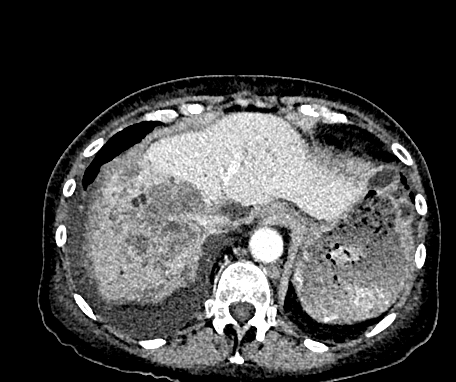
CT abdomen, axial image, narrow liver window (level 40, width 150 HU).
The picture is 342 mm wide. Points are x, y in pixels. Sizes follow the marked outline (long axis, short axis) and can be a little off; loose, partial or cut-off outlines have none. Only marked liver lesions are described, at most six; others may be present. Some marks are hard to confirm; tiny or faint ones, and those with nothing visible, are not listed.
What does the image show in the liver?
This slice shows a large slightly hypoattenuating mass mostly in the right hepatic lobe.
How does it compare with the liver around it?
It measures about 50 HU against about 65 HU in the liver around it.
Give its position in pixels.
Location on the image: (160, 224).